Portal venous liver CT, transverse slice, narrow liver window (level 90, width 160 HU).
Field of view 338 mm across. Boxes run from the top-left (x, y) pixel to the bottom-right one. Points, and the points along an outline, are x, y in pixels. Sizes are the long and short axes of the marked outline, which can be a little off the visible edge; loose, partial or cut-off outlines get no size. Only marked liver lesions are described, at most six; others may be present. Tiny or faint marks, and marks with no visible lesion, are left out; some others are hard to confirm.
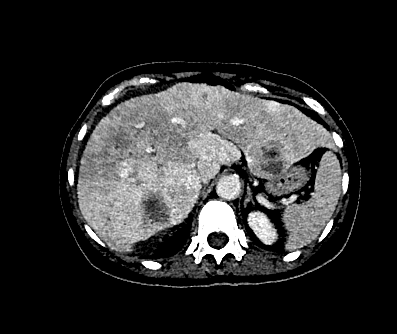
Description: Three marked liver lesions are seen on this slice. (1) Hypoattenuating lesion, 29 by 25 mm, in the liver, outline 270,141 275,141 280,145 281,152 285,162 283,169 277,174 264,172 258,168 256,165 255,160 256,152 262,146. (2) Oval poorly enhancing, hypoattenuating focal lesion, 28 by 21 mm, in the right lobe, posteriorly, outline 150,194 159,195 162,198 168,211 168,220 166,222 154,223 146,219 143,208 143,201. (3) Hypoattenuating lesion in the right liver lobe, at (121, 142). It is larger on the slices below. Lesion 1's attenuation is about 70 HU; the adjacent liver is about 105 HU.
IMPRESSION: Multiple liver lesions, up to 2.9 cm here. All are hypoattenuating to the liver.